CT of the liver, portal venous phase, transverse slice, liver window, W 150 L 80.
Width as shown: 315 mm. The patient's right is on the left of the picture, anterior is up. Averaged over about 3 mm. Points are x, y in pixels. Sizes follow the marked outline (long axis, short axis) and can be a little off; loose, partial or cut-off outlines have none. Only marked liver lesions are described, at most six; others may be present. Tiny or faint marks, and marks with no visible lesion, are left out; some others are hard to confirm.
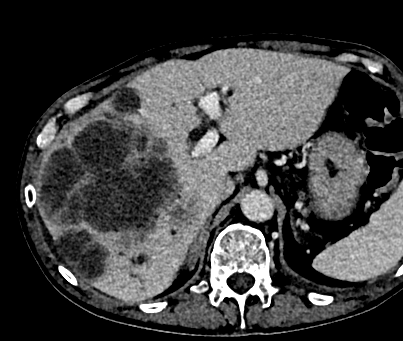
One marked liver lesion appears as three separate parts on this slice. (1a) Poorly enhancing, hypoattenuating part, 128 by 90 mm, mainly in the right lobe, at (116, 178). (1b) Ovoid hypoattenuating part, 46 by 30 mm, in the right hepatic lobe, posteriorly, at (77, 247). (1c) Rounded hypoattenuating part, 24 by 23 mm, mostly in the right hepatic lobe, at (125, 100). Part 1a is hypoattenuating to the liver parenchyma by about 50 HU (35 versus 85 HU).